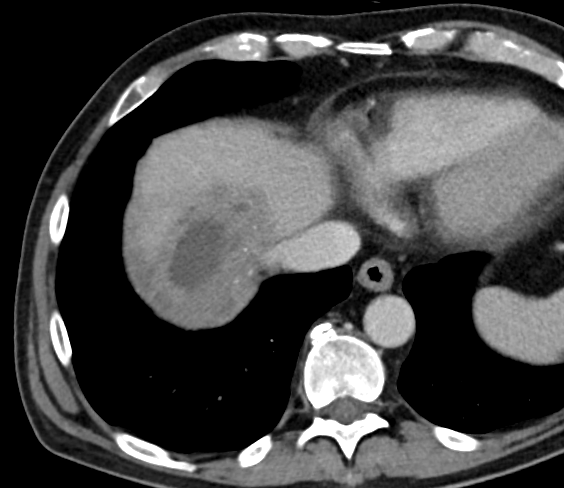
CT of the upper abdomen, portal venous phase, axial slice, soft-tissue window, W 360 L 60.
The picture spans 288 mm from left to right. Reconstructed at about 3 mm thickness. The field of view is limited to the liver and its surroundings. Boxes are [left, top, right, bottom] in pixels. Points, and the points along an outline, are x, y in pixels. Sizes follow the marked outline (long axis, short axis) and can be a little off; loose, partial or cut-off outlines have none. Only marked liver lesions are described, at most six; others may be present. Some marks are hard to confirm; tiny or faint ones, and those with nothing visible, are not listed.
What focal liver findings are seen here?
This slice shows an ovoid hypoattenuating lesion mainly in the right lobe, subcapsular, about 79 by 53 mm.
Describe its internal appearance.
It measures about 55 HU against about 100 HU in the liver around it. It enhances only in part, measuring from about 15 to 75 HU.
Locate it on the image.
Its edge follows 217,183 240,189 256,190 264,196 274,242 259,260 254,274 253,286 240,297 229,316 209,324 180,322 156,305 154,295 149,292 146,272 151,267 181,208 194,196.